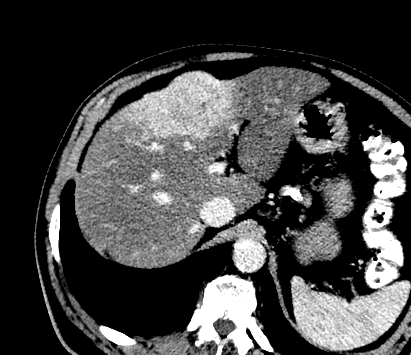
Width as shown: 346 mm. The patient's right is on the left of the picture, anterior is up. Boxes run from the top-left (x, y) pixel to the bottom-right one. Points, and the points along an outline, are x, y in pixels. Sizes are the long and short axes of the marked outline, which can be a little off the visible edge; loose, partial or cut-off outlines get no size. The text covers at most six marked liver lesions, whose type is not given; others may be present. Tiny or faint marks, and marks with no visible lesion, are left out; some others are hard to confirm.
CT of the upper abdomen, axial slice, narrow liver window (level 40, width 160 HU).
A mass lesion is seen in the left hepatic lobe, abutting the liver capsule. Position: (196, 97).